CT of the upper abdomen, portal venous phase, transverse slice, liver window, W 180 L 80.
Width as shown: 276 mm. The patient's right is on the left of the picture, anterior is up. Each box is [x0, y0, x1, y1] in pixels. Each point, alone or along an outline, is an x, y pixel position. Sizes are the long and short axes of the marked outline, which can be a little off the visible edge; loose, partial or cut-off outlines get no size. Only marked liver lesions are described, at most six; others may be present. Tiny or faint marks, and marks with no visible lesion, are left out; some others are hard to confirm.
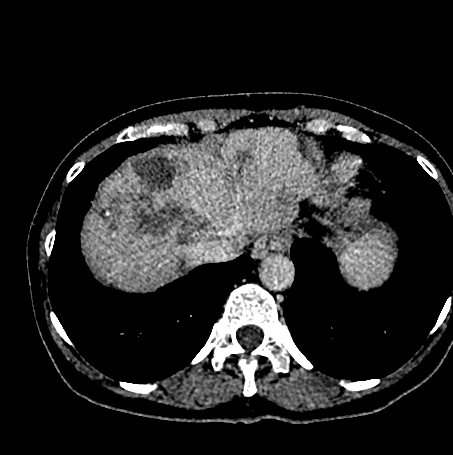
Two marked liver lesions are seen on this slice. (1) Large hypoattenuating mass lesion mostly in the right hepatic lobe, at (139, 207). (2) Hypoattenuating lesion, in the left liver lobe, at (240, 162). Lesion 1 measures about 55 HU against about 90 HU in the liver around it. It enhances only in part, measuring from about 25 to 90 HU. It may consist of adjoining lesions.